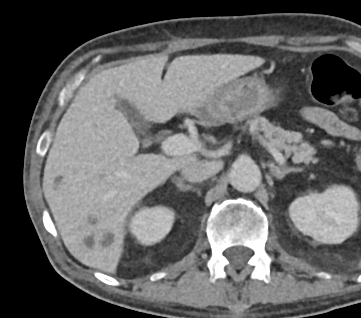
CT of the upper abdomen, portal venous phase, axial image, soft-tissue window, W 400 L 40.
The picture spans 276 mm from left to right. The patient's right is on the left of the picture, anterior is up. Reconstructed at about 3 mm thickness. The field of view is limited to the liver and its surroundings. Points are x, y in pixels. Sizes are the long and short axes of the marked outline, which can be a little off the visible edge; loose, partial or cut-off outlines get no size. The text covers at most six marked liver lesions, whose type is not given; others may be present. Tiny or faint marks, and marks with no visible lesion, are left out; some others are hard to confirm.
- Findings: Four focal liver lesions are marked on this slice. (1) Hypoattenuating lesion, 13 by 11 mm, in the right liver lobe, toward the back, at (108, 238). (2) Round hypoattenuating focal lesion, 10 by 10 mm, in the right liver lobe, posteriorly, at (89, 241). (3) Hypoattenuating focal lesion, 9 by 7 mm, in the right liver lobe, at (58, 180). (4) Hypoattenuating lesion in the right hepatic lobe, toward the back, at (93, 221). It is larger on the slices below. Lesion 3 is too small to characterize.
- Appearance: Lesion 1 measures about 30 HU against about 100 HU in the liver around it. It is well defined.
- Impression: Multiple liver lesions in the right lobe, up to 1.3 cm here. All are hypoattenuating to the liver.